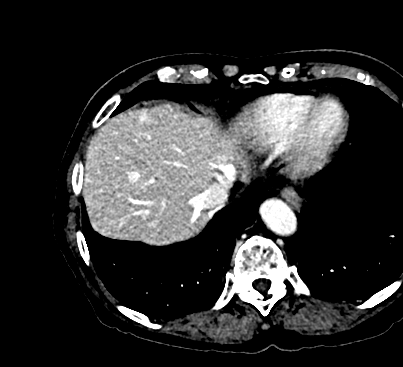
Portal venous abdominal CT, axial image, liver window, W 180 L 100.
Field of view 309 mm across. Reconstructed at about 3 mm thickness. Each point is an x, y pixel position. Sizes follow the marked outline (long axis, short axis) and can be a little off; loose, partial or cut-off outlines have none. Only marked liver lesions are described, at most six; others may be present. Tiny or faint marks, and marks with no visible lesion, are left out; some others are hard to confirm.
{"findings": "Hyperattenuating lesion in the right hepatic lobe, about 0.8 cm. It is too small to characterize.", "position": "(133, 175).", "impression": "Hyperattenuating lesion in the right hepatic lobe, up to 8 mm here."}